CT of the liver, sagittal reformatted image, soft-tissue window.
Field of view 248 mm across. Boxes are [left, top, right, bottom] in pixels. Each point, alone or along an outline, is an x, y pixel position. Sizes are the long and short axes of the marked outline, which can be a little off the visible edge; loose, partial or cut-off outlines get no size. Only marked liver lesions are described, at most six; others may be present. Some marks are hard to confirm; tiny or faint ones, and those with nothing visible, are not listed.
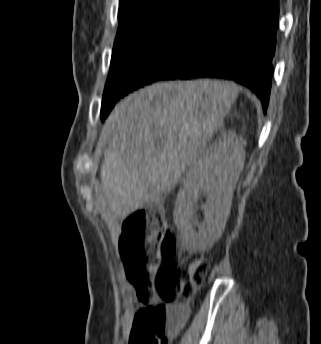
Lesion in the right hepatic lobe. Location on the image: (149, 134).